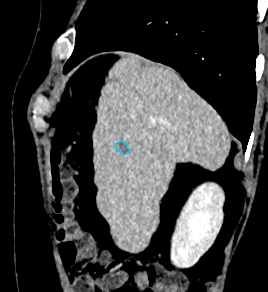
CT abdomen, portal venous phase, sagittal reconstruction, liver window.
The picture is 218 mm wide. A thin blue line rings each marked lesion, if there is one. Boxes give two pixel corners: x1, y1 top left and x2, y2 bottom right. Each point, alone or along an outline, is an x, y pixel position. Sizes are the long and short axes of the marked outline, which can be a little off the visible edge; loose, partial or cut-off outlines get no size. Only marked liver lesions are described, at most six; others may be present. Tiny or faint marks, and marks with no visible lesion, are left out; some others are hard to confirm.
{"findings": "This plane shows an ovoid hypoattenuating focal lesion in the right hepatic lobe, about 11 x 7 mm.", "appearance": "Its attenuation is about 70 HU; the adjacent liver is about 100 HU.", "impression": "Ovoid hypoattenuating focal lesion in the right hepatic lobe, 1.1 cm on this plane."}